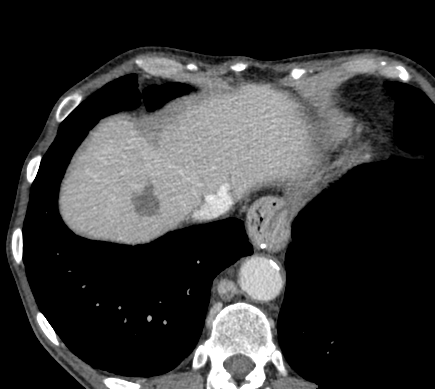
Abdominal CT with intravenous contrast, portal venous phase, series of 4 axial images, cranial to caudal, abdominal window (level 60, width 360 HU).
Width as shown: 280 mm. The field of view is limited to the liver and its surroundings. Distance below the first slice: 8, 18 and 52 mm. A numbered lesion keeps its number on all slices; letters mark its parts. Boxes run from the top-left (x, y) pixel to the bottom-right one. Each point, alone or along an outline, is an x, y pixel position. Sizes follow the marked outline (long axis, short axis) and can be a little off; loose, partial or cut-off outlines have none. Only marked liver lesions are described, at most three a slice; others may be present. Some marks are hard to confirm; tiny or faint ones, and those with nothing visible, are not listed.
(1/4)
(1) There is a hypoattenuating lesion in the liver, measuring about 20 by 19 mm. It measures about 40 HU against about 115 HU in the liver around it. It is well circumscribed. Location on the image: (131, 185) to (159, 216).
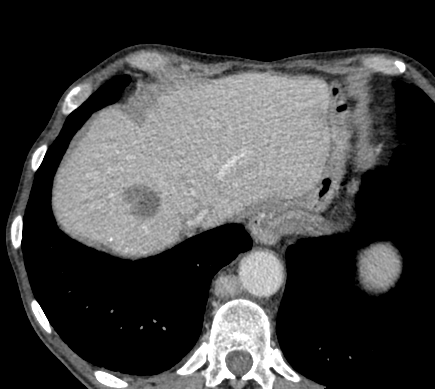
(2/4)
(1) There is a poorly enhancing, hypoattenuating lesion in the liver, measuring about 25 by 20 mm. It is hypoattenuating to the liver parenchyma by about 70 HU (50 versus 120 HU). Its margin is well defined. It lies within (124, 185) to (159, 218).
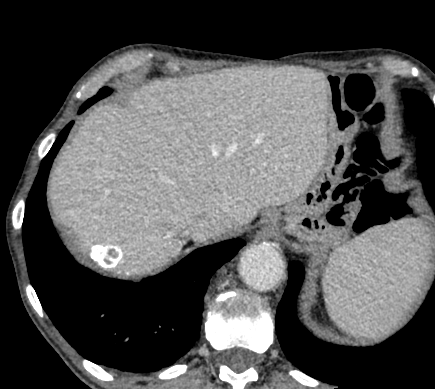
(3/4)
(2) There is an oval hyperattenuating lesion in the right liver lobe, measuring about 18 by 12 mm. Its attenuation is about 225 HU; the adjacent liver is about 115 HU. A markedly hyperattenuating focus of over 500 HU lies within it at (96, 255). Location on the image: (92, 248) to (118, 266).
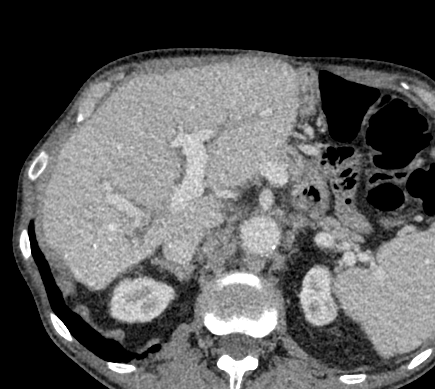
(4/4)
No liver lesion is outlined on this slice. The liver measures about 115 HU.
IMPRESSION: The scan holds two marked liver lesions. The largest is 2.4 x 2.2 x 2.2 cm in extent (transverse x anteroposterior x craniocaudal), about 5.8 mL. Total marked lesion volume is about 7.6 mL.